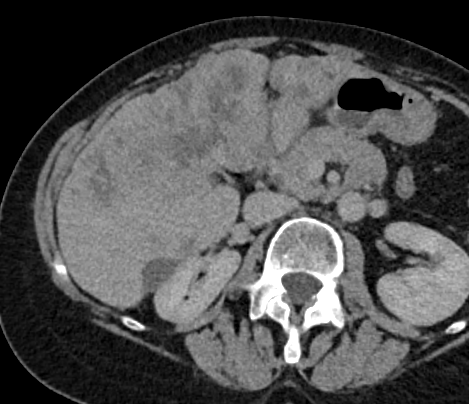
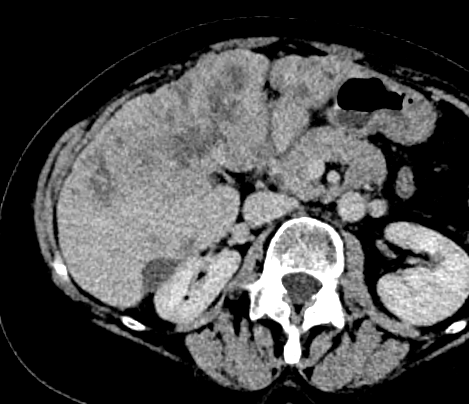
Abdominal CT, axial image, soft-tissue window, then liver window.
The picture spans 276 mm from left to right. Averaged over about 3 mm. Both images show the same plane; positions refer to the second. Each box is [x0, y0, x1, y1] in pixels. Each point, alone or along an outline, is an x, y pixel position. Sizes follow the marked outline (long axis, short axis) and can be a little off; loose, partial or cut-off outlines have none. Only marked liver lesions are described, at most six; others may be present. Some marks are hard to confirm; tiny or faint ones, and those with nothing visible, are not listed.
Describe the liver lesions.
This slice shows three marked areas, which belong to two liver lesions. (1a) Large lobulated mildly hypoattenuating part, mainly in the right lobe, at (214, 108). (1b) Heterogeneous part, in the left lobe, subcapsular, at (298, 89). (2) 1.1 x 1.0 cm hypoattenuating lesion in the right lobe, outline 186,238 193,238 196,243 195,250 190,254 184,254 180,251 181,242.
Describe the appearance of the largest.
Part 1a is hypoattenuating to the liver parenchyma by about 15 HU (60 versus 75 HU). It could be a cluster of lesions or two adjacent lesions that have merged.